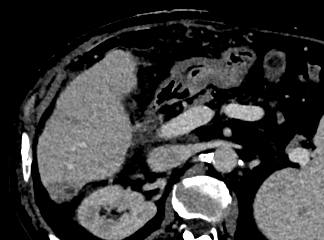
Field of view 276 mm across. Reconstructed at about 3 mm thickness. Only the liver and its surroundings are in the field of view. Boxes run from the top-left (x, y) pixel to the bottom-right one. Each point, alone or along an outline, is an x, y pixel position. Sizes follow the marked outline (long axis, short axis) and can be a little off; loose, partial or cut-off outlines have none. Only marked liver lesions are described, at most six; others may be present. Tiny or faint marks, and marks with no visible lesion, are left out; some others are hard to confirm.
CT of the upper abdomen with intravenous contrast, portal venous phase, axial image, narrow liver window (level 90, width 200 HU).
This slice shows a hypoattenuating lesion in the liver. It is hypoattenuating to the liver parenchyma by about 25 HU (70 versus 95 HU). Position: (58, 188).